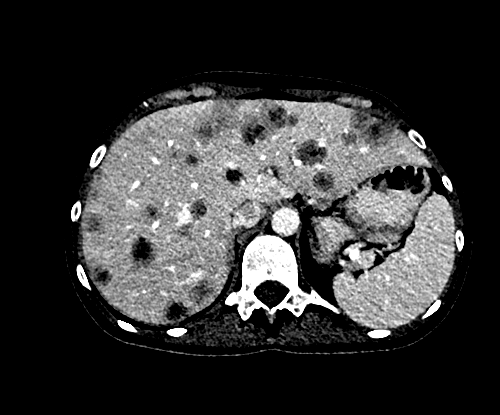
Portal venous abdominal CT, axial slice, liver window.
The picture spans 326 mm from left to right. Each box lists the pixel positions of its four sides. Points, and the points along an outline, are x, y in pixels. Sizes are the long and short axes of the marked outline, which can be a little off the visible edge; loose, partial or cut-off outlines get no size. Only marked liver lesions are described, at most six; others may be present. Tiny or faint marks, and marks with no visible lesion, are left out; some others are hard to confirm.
On this image: There are 14 marked areas on this slice; they are parts of 12 liver lesions. (1a) Oval hypoattenuating part mainly in the left lobe, at (266, 118). It is larger on the slices below. (2) 34 x 22 mm hypoattenuating lesion in the left hepatic lobe, within left=343, top=114, right=393, bottom=147. (3) 19 x 16 mm hypoattenuating lesion in the left hepatic lobe, within left=297, top=140, right=325, bottom=164. (4) 19 x 15 mm hypoattenuating, poorly enhancing lesion in the right liver lobe, within left=131, top=238, right=153, bottom=266. (5) Rounded hypoattenuating lesion, 15 x 13 mm, in the liver, within left=313, top=171, right=333, bottom=191. (6) Rounded hypoattenuating, poorly enhancing lesion, 15 x 13 mm, in the right liver lobe, posteriorly, within left=166, top=302, right=187, bottom=322. Part 1a's attenuation is about 100 HU; the adjacent liver is about 145 HU. It shows heterogeneous contrast enhancement, from about 50 to 135 HU.
Summary: Multiple liver lesions in both lobes. All are hypoattenuating to the liver.